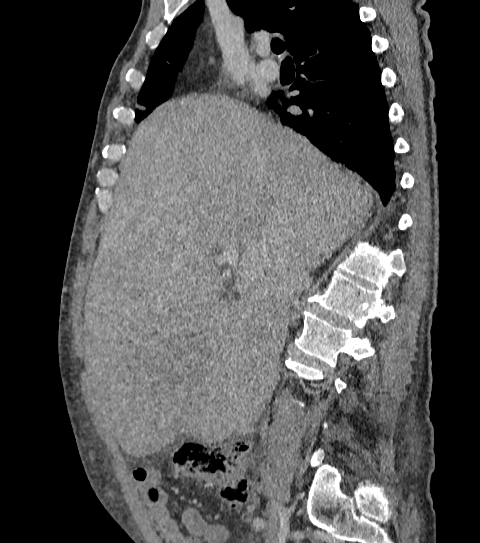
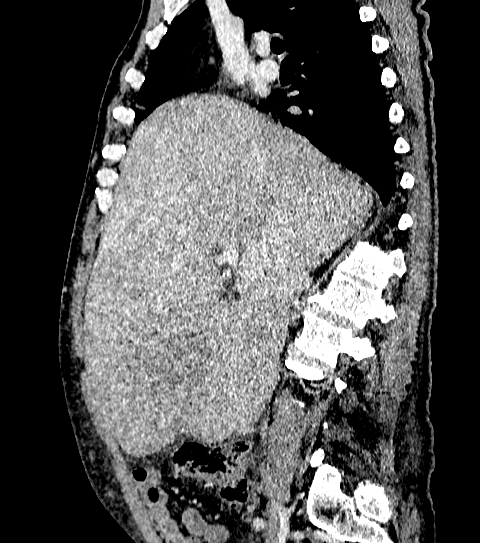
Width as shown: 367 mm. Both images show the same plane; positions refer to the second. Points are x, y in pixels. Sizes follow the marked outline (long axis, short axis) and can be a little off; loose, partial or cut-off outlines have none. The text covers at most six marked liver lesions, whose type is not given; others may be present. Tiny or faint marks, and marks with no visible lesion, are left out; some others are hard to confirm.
CT of the liver, sagittal reconstruction, soft-tissue window, then liver window.
A faintly hypoattenuating mass lesion is seen mainly in the left lobe. Its attenuation is about 55 HU; the adjacent liver is about 65 HU. It lies at (183, 361).